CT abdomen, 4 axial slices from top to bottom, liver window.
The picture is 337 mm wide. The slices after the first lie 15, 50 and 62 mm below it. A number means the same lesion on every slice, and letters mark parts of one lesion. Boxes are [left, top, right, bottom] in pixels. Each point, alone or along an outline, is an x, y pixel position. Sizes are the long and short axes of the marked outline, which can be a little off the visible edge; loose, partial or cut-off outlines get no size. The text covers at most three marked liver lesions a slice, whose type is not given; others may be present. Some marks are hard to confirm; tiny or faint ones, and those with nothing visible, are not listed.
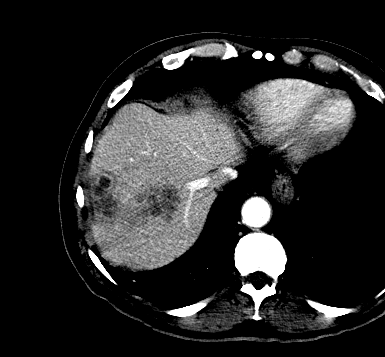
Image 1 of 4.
Two marked liver lesions are seen on this slice. (1) 4.7 x 3.4 cm hypoattenuating mass lesion in the right liver lobe, within [133, 184, 180, 220]. (2) Ovoid hypoattenuating lesion in the right lobe, at (102, 204). This slice passes near its upper end. Lesion 1's attenuation is about 70 HU; the adjacent liver is about 105 HU.
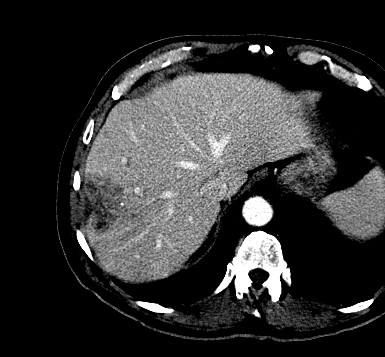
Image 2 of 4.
(2) Hypoattenuating mass lesion in the right hepatic lobe. It is larger on the slices below. It is hypoattenuating to the liver parenchyma by about 40 HU (65 versus 105 HU). Location on the image: (102, 202).
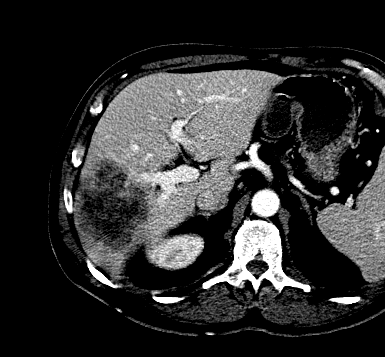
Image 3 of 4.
(2) This slice shows a hypoattenuating mass lesion in the right hepatic lobe, about 8.1 x 6.4 cm. It is hypoattenuating to the liver parenchyma by about 55 HU (50 versus 105 HU). Its bounding box is [77, 159, 148, 250].
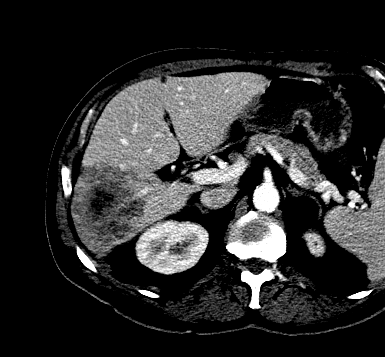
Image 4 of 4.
(2) This slice shows a hypoattenuating mass lesion in the right lobe, about 7.2 x 5.5 cm. It measures about 65 HU against about 105 HU in the liver around it. It is heterogeneous, ranging from about 25 to 90 HU. Location on the image: [74, 165, 144, 241].
Impression: Two marked liver lesions are seen on these slices in the right lobe. The largest spans 67 mm transverse, 84 mm anteroposterior and 95 mm craniocaudal, volume about 180 mL.